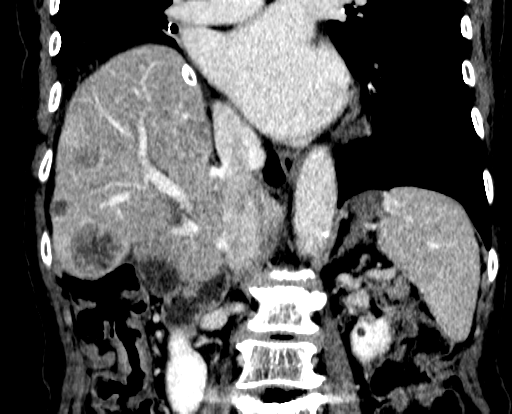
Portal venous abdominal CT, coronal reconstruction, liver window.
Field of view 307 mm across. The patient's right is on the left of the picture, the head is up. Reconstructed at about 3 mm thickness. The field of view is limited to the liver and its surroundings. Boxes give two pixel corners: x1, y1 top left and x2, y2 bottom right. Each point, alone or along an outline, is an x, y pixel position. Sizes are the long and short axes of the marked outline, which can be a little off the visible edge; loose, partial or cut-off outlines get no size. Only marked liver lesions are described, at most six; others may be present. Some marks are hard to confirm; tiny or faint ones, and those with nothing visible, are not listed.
At least three marked liver lesions are seen on this plane. (1) Round hypoattenuating lesion, 3.2 x 2.9 cm, in the right hepatic lobe, outline 85,225 99,225 100,227 108,228 114,233 120,243 120,251 109,268 100,269 99,271 82,271 71,263 69,252 70,242 75,233. (2) Oval hypoattenuating lesion, in the right lobe, at (85, 158). Only its margin lies in this plane. (3) 1.0 x 0.8 cm rounded hypoattenuating, poorly enhancing lesion in the right hepatic lobe, outline 58,200 63,200 66,203 65,211 60,214 56,214 53,211 53,205. Lesion 1 measures about 65 HU against about 105 HU in the liver around it.